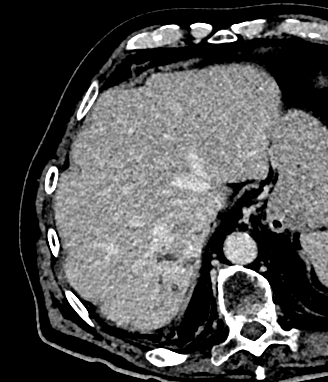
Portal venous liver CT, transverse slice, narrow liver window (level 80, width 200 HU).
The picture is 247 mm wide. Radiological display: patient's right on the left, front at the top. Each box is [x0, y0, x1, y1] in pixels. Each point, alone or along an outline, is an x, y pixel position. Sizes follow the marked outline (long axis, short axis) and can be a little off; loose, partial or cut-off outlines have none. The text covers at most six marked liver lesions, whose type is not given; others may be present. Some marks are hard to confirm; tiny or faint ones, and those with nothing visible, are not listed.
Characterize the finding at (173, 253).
Hypoattenuating focal lesion in the right liver lobe. It is larger on the slices below. It is hypoattenuating to the liver parenchyma by about 30 HU (85 versus 115 HU).
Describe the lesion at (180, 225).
Hypoattenuating focal lesion in the liver. It is larger on the slices below. It measures about 80 HU against about 110 HU in the liver around it.
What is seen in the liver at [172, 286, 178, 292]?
Hypoattenuating lesion in the right hepatic lobe, toward the back, about 6 mm. At this size it is too small to characterize.